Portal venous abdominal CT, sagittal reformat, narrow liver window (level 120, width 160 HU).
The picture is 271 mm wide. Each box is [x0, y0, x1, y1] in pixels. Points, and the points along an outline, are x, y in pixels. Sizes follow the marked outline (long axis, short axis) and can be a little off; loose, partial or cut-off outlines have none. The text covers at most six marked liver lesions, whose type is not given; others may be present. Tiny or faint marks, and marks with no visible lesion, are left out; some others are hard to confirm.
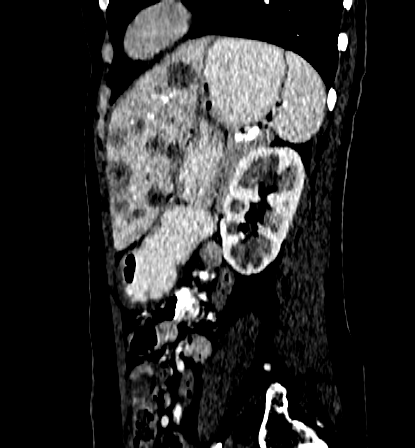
Findings: This plane shows six marked areas, which belong to three liver lesions. (1a) Hypoattenuating part, in the left liver lobe, at (120, 173). (2) 2.2 x 2.0 cm rounded hypoattenuating focal lesion in the liver, outline 176,60 192,64 197,71 198,77 196,82 191,84 188,89 172,89 167,82 168,64 170,62 175,62. (3) Hypoattenuating focal lesion, in the liver, at (155, 145). Only its margin lies in this plane. (1b) Hypoattenuating part, 1.5 x 1.4 cm, in the liver, outline 151,186 159,186 159,188 164,191 165,201 162,206 148,206 146,204 145,193 151,188. (1c) Hypoattenuating part in the left liver lobe, at (139, 126). (1d) Hypoattenuating part, 1.2 x 0.8 cm, in the left liver lobe, outline 125,131 127,135 124,144 121,146 113,144 114,136 116,136 117,133 124,133. Part 1a is hypoattenuating to the liver parenchyma by about 40 HU (100 versus 140 HU). It shows heterogeneous contrast enhancement, from about 65 to 130 HU. Its outline is notched, as when neighboring lesions touch.
IMPRESSION: Multiple liver lesions. All are hypoattenuating to the liver.